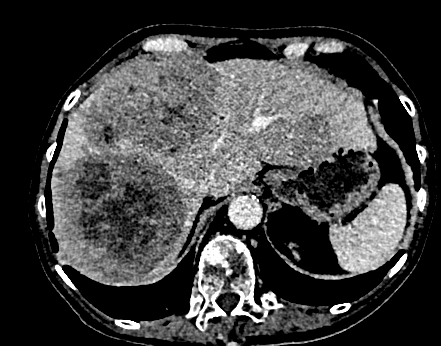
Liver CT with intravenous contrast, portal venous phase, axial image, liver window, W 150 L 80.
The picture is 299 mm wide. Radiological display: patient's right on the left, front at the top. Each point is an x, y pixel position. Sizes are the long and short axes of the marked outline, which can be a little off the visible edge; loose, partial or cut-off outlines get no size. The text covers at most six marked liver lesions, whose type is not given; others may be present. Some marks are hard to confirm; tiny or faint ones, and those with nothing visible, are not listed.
FINDINGS: There are at least three marked areas on this slice; they are parts of at least two liver lesions. (1a) Large poorly enhancing, hypoattenuating part mainly in the right lobe, at (124, 204). (1b) Hypoattenuating part, 98 x 70 mm, in the liver, at (167, 108). (2) Slightly hypoattenuating mass, in the left lobe, at (311, 140). Part 1a's attenuation is about 50 HU; the adjacent liver is about 90 HU.
Impression: Multiple liver lesions in both lobes. All are hypoattenuating to the liver.